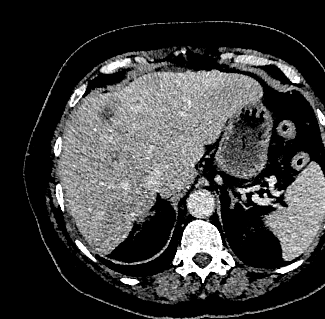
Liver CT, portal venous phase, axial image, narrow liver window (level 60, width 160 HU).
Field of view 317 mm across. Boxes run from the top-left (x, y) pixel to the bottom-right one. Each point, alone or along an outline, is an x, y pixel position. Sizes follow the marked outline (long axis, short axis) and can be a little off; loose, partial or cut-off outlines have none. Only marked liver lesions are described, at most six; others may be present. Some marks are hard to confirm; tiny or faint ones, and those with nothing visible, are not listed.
This slice shows at least two marked liver lesions. (1) Rounded poorly enhancing, hypoattenuating lesion, 19 x 16 mm, in the right liver lobe, toward the front, outline 111,105 113,105 115,108 115,116 111,122 103,121 99,116 99,112 102,108. (2) Hypoattenuating lesion, in the right lobe, at (115, 156). This slice passes near its lower end. Lesion 1's attenuation is about 40 HU; the adjacent liver is about 75 HU.